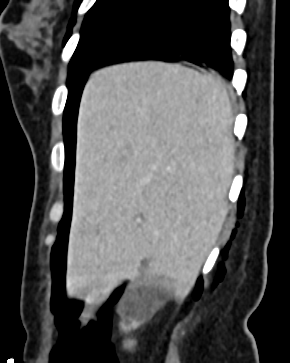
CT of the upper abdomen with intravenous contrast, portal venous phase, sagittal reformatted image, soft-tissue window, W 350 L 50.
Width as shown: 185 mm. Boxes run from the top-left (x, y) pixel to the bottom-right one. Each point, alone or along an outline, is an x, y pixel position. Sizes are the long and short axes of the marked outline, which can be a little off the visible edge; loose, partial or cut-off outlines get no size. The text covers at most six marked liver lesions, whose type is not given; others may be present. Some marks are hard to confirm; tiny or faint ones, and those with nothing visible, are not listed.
Findings: There is an ovoid hypoattenuating lesion in the right lobe, measuring about 11 by 6 mm. Its attenuation is about 40 HU; the adjacent liver is about 100 HU. It is well defined. It lies within (138, 258) to (149, 274).
Impression: Ovoid hypoattenuating lesion in the right lobe, 1.1 cm on this plane.